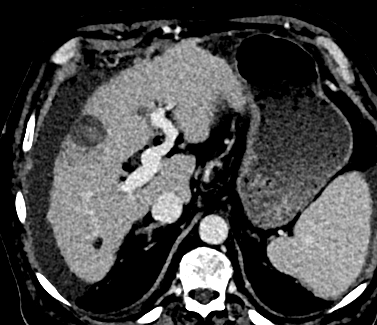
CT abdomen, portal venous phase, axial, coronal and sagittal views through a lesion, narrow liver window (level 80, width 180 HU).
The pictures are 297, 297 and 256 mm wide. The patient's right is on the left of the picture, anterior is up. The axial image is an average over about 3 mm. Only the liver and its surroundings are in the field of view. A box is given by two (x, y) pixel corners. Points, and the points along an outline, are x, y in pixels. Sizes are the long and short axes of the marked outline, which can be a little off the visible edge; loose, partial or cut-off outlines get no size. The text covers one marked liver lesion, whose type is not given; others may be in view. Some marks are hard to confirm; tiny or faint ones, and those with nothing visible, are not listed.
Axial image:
There is a poorly enhancing, hypoattenuating mass lesion mostly in the right hepatic lobe, measuring about 30 x 28 mm. Its attenuation is about 40 HU; the adjacent liver is about 90 HU. Its bounding box is (69, 114)-(106, 148).
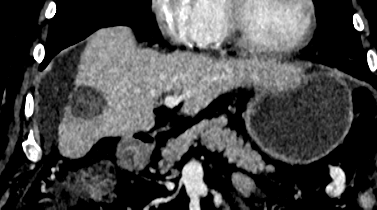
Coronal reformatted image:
30 x 27 mm. It lies within (69, 85)-(106, 118).
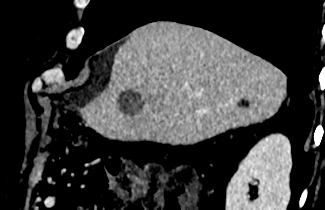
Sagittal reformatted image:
23 x 21 mm. Location on the image: (117, 89)-(144, 116).
Impression: The lesion is 3.0 x 2.8 x 2.7 cm in extent (transverse x anteroposterior x craniocaudal), about 11 mL.